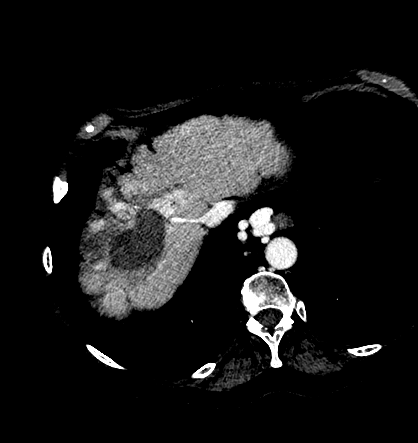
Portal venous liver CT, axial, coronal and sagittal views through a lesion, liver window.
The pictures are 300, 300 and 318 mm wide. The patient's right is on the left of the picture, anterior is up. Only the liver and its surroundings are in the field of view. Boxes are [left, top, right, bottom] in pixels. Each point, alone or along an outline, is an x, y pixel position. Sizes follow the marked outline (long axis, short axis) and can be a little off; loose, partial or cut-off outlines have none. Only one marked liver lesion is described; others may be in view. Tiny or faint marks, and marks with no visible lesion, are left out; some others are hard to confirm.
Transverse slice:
A large poorly enhancing, hypoattenuating lesion is seen in the right liver lobe. Its attenuation is about 55 HU; the adjacent liver is about 115 HU. Position: (140, 246).
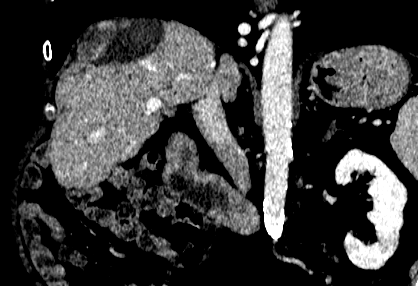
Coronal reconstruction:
60 by 34 mm. Its bounding box is [82, 17, 164, 63].
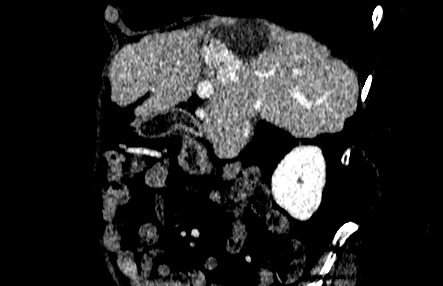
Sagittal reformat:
45 by 33 mm. Location on the image: [210, 17, 270, 62].
IMPRESSION: Large poorly enhancing, hypoattenuating lesion in the right liver lobe.